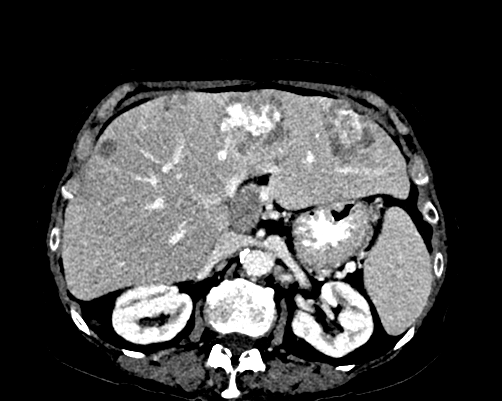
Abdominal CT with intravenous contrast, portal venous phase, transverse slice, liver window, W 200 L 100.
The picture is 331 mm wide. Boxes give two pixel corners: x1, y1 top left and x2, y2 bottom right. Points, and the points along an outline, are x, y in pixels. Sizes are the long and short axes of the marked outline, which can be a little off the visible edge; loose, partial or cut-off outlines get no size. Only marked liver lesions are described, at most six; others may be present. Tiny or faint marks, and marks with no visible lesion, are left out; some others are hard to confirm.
{"findings": "At least three marked liver lesions are seen on this slice. (1) Heterogeneously enhancing lesion, 4.6 x 4.5 cm, in the left lobe, within x1=223 y1=93 x2=288 y2=152. (2) Lesion with heterogeneous contrast enhancement in the left lobe, at (351, 136). (3) Round hypoattenuating lesion, in the right hepatic lobe, at (107, 148). This slice passes near its lower end.", "impression": "Multiple liver lesions in both lobes."}